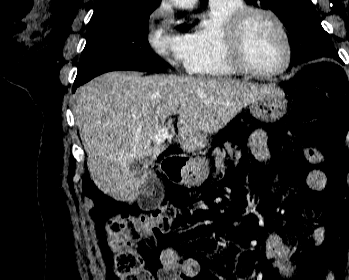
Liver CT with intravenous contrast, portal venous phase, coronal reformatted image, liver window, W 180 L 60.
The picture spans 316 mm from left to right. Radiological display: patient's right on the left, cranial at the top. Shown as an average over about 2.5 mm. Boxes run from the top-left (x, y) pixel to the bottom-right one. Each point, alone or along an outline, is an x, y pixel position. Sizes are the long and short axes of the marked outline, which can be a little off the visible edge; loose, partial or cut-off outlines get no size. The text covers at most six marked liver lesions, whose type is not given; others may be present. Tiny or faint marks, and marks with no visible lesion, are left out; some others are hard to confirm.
FINDINGS: A rounded poorly enhancing, hypoattenuating focal lesion is seen in the liver; it measures about 17 x 16 mm on this plane. It measures about 40 HU against about 80 HU in the liver around it. Location on the image: (130, 159) to (146, 176).
Conclusion: Rounded poorly enhancing, hypoattenuating focal lesion in the liver, up to 1.7 cm here.